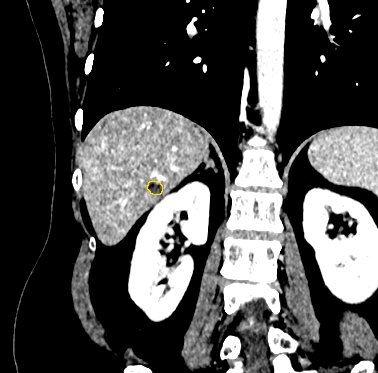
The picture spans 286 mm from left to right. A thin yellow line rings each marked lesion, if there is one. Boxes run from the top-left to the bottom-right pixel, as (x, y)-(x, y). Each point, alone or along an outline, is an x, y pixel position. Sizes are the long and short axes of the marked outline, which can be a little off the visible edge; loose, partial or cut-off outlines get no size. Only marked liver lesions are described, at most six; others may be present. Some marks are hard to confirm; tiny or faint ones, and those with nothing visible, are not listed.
Liver CT, portal venous phase, coronal reconstruction, liver window, W 180 L 70.
- Findings: There is a hypoattenuating lesion in the right hepatic lobe, measuring about 1.1 x 0.9 cm.
- Appearance: Its attenuation is about 30 HU; the adjacent liver is about 95 HU. Its margin is well defined.
- Impression: Hypoattenuating lesion in the right hepatic lobe, 1.1 cm on this plane.